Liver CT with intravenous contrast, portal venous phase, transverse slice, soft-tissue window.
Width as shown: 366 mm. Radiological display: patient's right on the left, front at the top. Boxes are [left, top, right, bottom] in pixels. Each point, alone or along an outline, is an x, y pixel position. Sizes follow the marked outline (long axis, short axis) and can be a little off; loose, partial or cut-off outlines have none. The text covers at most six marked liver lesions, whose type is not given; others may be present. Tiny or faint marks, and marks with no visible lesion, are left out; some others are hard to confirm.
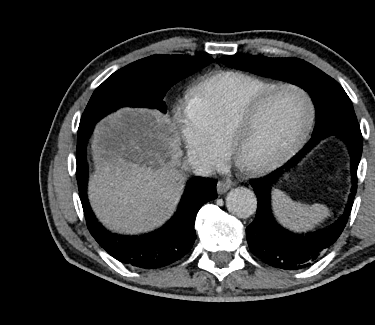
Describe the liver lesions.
An ovoid hypoattenuating, poorly enhancing mass is seen mainly in the right lobe; it measures about 89 by 58 mm on this slice.
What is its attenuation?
Its attenuation is about 35 HU; the adjacent liver is about 75 HU.
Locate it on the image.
It lies within [91, 108, 179, 170].